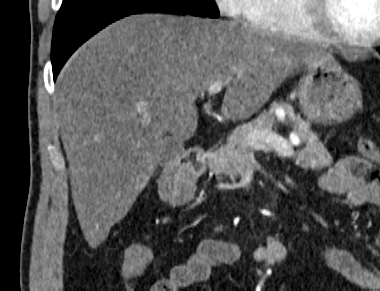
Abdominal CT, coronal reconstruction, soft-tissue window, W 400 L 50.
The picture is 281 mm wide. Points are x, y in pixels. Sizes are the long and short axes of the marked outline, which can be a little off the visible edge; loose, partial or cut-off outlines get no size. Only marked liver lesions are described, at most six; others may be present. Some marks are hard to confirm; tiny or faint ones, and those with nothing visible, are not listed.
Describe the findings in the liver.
A lesion is seen in the left lobe.
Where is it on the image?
Position: (319, 57).